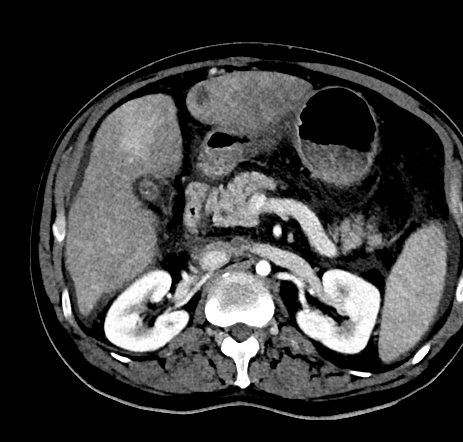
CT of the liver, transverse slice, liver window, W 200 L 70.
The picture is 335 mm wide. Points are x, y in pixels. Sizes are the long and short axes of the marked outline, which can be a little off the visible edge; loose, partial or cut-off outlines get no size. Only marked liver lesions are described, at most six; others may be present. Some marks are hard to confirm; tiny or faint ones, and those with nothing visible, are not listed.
- Findings: Hypoattenuating focal lesion in the left lobe. This slice passes near its lower end.
- Appearance: Its attenuation is about 40 HU; the adjacent liver is about 75 HU.
- Position: (201, 95).
- Impression: Hypoattenuating focal lesion in the left lobe.